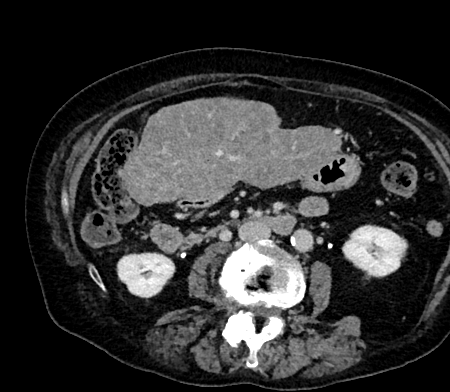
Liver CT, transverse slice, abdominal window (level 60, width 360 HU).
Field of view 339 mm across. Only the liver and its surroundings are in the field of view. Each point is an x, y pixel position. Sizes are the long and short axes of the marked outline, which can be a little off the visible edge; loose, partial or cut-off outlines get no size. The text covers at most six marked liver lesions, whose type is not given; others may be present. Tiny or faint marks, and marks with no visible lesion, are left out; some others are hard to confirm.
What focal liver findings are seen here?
This slice shows a hypoattenuating lesion in the left hepatic lobe.
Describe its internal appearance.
Its attenuation is about 55 HU; the adjacent liver is about 75 HU.
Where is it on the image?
Position: (254, 128).